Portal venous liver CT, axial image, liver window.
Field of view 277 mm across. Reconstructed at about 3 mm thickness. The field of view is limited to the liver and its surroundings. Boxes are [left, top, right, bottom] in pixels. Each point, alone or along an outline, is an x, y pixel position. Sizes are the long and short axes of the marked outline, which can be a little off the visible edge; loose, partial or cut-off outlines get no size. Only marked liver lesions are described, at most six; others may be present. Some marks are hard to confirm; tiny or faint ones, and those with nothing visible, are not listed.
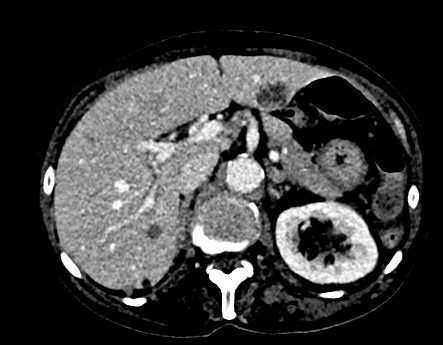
At least three marked liver lesions are seen on this slice. (1) Oval poorly enhancing, hypoattenuating lesion, 2.1 x 1.5 cm, in the left lobe, within [256, 82, 288, 107]. (2) 1.0 x 0.8 cm hypoattenuating lesion in the right hepatic lobe, posteriorly, within [147, 225, 160, 238]. (3) Hypoattenuating focal lesion in the right hepatic lobe, toward the back, at (146, 282). This slice passes near its upper end. Lesion 1 measures about 50 HU against about 105 HU in the liver around it.